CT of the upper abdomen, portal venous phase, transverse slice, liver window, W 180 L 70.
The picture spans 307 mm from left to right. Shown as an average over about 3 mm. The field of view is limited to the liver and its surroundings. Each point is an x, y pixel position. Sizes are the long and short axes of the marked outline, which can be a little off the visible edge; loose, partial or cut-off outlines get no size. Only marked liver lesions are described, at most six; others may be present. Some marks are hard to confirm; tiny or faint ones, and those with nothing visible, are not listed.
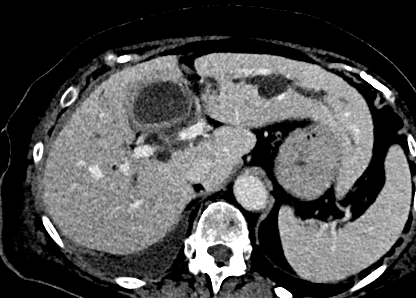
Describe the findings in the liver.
Three marked liver lesions are seen on this slice. (1) Ovoid hypoattenuating lesion, in the liver, at (161, 101). This slice passes near its lower end. (2) 23 x 17 mm oval hypoattenuating lesion in the left hepatic lobe, at (271, 86). (3) Rounded hypoattenuating focal lesion, 11 x 10 mm, in the liver, at (164, 155).
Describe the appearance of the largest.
Lesion 1 measures about 20 HU against about 70 HU in the liver around it.